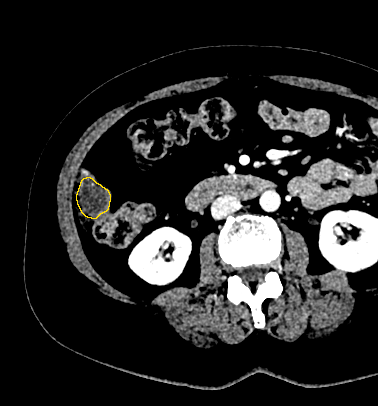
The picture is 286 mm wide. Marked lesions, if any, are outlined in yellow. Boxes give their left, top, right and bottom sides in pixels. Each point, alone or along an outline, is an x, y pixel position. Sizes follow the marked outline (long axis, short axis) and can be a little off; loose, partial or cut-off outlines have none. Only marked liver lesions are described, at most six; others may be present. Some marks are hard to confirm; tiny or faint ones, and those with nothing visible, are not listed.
Abdominal CT with intravenous contrast, portal venous phase, transverse slice, liver window, W 180 L 70.
Findings: This slice shows a lesion in the right liver lobe, about 31 x 24 mm.
IMPRESSION: Lesion in the right liver lobe, 3.1 cm on this slice.